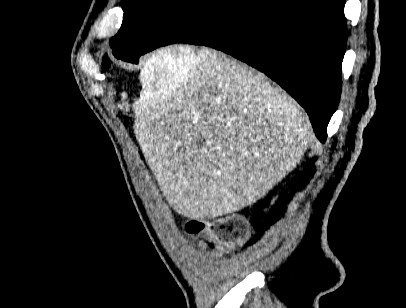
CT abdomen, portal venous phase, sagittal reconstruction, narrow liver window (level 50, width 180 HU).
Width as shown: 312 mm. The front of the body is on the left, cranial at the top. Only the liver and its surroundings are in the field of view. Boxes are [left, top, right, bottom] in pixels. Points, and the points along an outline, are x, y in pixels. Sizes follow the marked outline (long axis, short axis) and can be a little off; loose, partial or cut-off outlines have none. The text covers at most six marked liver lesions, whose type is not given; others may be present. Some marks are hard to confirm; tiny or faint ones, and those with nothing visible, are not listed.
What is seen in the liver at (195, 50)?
Hypoattenuating focal lesion in the right liver lobe.
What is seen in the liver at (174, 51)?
Lesion in the right lobe, abutting the liver capsule, about 10 by 8 mm.
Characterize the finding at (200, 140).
Hypoattenuating lesion in the right lobe, about 9 mm.